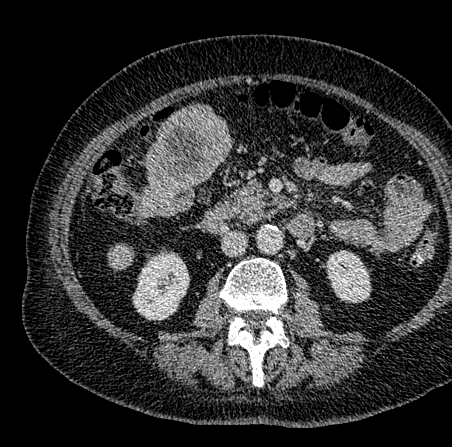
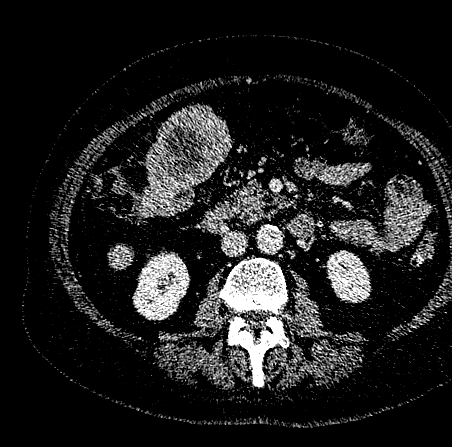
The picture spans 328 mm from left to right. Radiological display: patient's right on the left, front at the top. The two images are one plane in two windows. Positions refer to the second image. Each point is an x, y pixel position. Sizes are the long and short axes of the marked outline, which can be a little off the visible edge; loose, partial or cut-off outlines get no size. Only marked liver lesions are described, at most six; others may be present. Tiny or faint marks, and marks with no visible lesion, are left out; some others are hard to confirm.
Portal venous liver CT, axial slice, shown in an abdominal window and a narrow liver window.
On this image: This slice shows a poorly enhancing, hypoattenuating lesion in the liver. Its attenuation is about 40 HU; the adjacent liver is about 80 HU. Location on the image: (195, 156).
IMPRESSION: Poorly enhancing, hypoattenuating lesion in the liver on this slice.